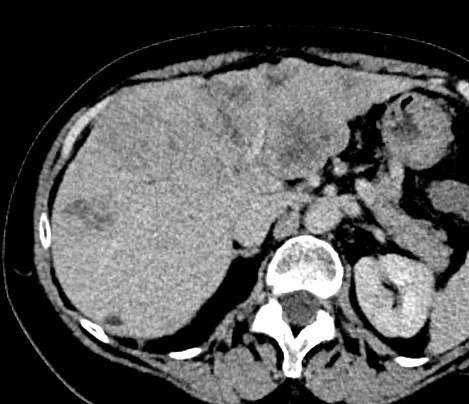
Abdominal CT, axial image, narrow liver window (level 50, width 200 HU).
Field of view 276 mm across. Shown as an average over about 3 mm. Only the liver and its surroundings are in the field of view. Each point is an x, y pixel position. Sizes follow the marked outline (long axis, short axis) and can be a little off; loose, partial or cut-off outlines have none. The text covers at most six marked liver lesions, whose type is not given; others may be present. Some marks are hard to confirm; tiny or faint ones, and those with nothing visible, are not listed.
This slice shows at least seven marked areas, which belong to at least five liver lesions. (1) Hypoattenuating mass, 47 by 38 mm, mainly in the left lobe, at (301, 138). (2a) Hypoattenuating part, in the liver, at (219, 101). (2b) Slightly hypoattenuating part, in the right liver lobe, toward the front, at (128, 139). (3) 32 by 20 mm hypoattenuating mass lesion in the right lobe, at (92, 215). (2c) 23 by 14 mm oval hypoattenuating part in the left lobe, at (275, 77). (4) 14 by 13 mm rounded hypoattenuating focal lesion in the left hepatic lobe, at (350, 84). Lesion 1's attenuation is about 50 HU; the adjacent liver is about 70 HU.